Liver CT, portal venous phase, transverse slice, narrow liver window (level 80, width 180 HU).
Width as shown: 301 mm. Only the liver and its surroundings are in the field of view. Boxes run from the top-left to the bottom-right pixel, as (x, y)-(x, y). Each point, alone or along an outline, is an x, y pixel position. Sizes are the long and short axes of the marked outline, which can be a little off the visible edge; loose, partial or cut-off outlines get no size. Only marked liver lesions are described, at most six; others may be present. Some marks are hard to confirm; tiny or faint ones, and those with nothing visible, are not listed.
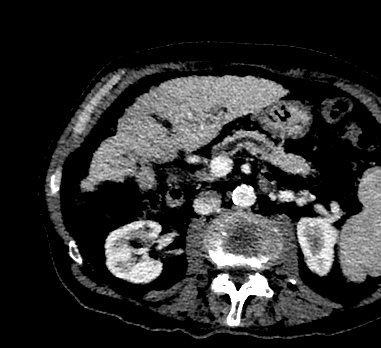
Findings: There is a hypoattenuating lesion in the left lobe. It measures about 60 HU against about 100 HU in the liver around it. It lies at (216, 111).
Conclusion: Hypoattenuating lesion in the left lobe on this slice.